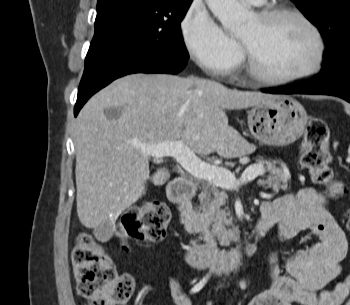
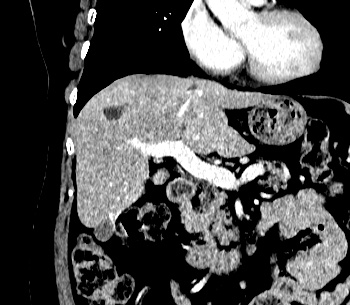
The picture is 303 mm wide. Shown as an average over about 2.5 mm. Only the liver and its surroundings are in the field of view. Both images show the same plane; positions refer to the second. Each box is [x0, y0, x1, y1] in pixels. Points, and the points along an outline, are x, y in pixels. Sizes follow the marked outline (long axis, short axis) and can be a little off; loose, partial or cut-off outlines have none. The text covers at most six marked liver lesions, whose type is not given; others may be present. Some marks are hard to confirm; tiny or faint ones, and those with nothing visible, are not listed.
CT of the upper abdomen, portal venous phase, coronal reconstruction, shown in an abdominal window and a narrow liver window.
FINDINGS: Four focal liver lesions are marked on this plane. (1) Ovoid poorly enhancing, hypoattenuating focal lesion, 2.0 x 1.4 cm, in the right hepatic lobe, within [96, 220, 112, 239]. (2) 1.8 x 1.3 cm hypoattenuating focal lesion in the right liver lobe, within [104, 106, 122, 119]. (3) Hypoattenuating lesion, 0.8 x 0.5 cm, in the liver, within [189, 84, 196, 89]. (4) Hypoattenuating lesion, in the liver, at (183, 128). Lesion 1's attenuation is about 45 HU; the adjacent liver is about 80 HU.
Conclusion: Four liver lesions, the largest 2.0 cm on this plane. All are hypoattenuating to the liver.